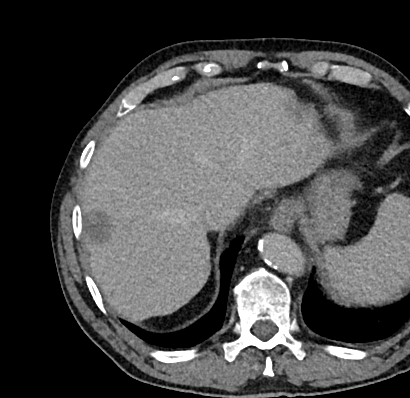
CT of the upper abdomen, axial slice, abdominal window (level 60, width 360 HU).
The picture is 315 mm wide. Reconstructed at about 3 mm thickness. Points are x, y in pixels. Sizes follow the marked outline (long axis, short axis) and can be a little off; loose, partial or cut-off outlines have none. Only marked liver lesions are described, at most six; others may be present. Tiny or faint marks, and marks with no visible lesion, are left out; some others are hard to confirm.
Two focal liver lesions are marked on this slice. (1) 28 x 25 mm rounded hypoattenuating lesion in the right lobe, at (98, 226). (2) Hypoattenuating focal lesion in the left hepatic lobe, at (294, 108). Lesion 1 measures about 45 HU against about 85 HU in the liver around it.